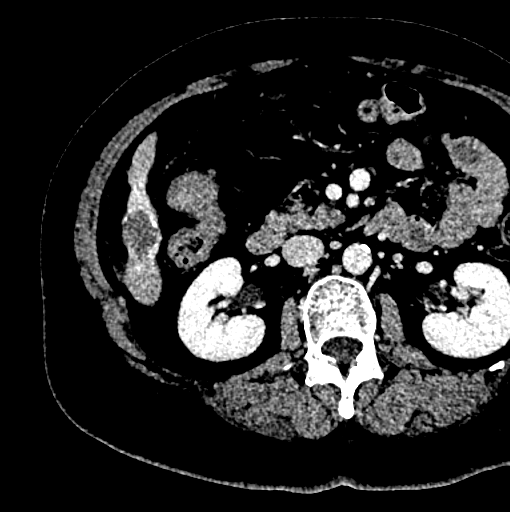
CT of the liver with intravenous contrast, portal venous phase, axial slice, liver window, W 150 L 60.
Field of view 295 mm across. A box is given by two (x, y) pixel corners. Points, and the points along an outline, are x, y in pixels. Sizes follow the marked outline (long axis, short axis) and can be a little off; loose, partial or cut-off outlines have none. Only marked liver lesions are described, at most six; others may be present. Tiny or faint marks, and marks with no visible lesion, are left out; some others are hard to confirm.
{"findings": "Lesion in the right hepatic lobe, subcapsular, about 2.5 x 1.9 cm.", "position": "Its edge follows (140, 213) (147, 217) (155, 229) (157, 237) (153, 247) (143, 255) (138, 255) (131, 250) (125, 240) (124, 234) (124, 226) (128, 218).", "impression": "Lesion in the right hepatic lobe, 2.5 cm on this slice."}